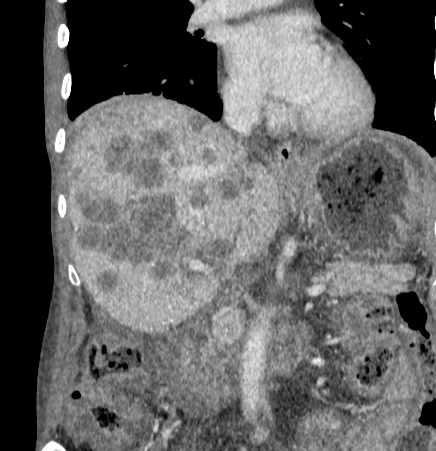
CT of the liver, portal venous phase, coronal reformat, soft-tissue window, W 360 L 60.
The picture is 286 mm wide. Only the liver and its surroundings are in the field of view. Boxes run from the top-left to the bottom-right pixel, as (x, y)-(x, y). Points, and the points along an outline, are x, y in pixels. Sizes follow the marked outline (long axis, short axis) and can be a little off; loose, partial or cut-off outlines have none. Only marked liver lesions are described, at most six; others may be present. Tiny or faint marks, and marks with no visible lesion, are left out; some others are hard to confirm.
- Findings: This plane shows seven marked areas, which belong to three liver lesions. (1a) Large hypoattenuating part, in the right lobe, at (145, 233). (1b) Hypoattenuating, poorly enhancing part in the liver, at (218, 250). (1c) Hypoattenuating, poorly enhancing part, in the liver, at (229, 187). (1d) Rounded poorly enhancing, hypoattenuating part, 1.6 x 1.4 cm, in the right lobe, within (97, 270)-(118, 290). (1e) Oval hypoattenuating part, 1.6 x 1.2 cm, in the liver, within (190, 184)-(208, 208). (2) Rounded hypoattenuating, poorly enhancing focal lesion, 1.2 x 1.1 cm, in the liver, abutting the liver capsule, within (190, 114)-(207, 130).
- Appearance: Part 1a measures about 60 HU against about 115 HU in the liver around it. It is partially enhancing, ranging from about 30 to 95 HU. It may consist of adjoining lesions.
- Impression: Multiple liver lesions. All are hypoattenuating to the liver.